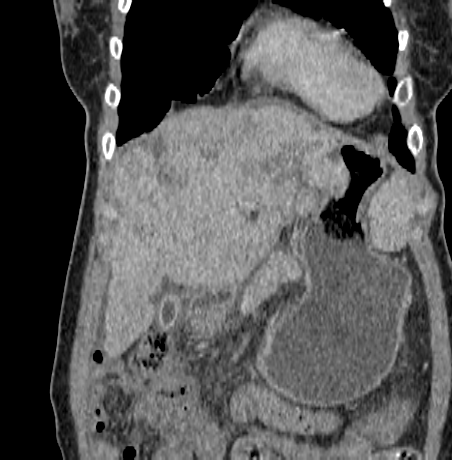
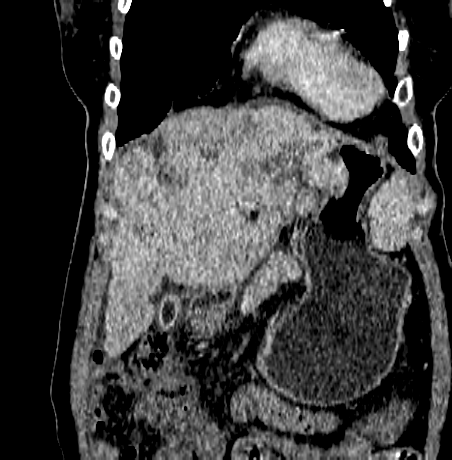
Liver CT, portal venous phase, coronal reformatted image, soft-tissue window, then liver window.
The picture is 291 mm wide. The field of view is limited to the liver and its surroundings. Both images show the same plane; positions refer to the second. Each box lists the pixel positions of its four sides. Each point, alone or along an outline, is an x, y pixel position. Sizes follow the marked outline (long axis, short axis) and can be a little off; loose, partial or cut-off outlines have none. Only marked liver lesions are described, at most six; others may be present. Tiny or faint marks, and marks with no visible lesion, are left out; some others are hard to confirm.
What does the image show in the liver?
There are at least five marked areas on this plane; they are parts of at least four liver lesions. (1a) Lobulated hypoattenuating part, in the left liver lobe, at (278, 166). (2) Hypoattenuating lesion in the liver, at (170, 175). This plane passes near its edge. (3) Oval hypoattenuating focal lesion, 15 x 11 mm, in the left lobe, within left=240, top=115, right=257, bottom=136. (4) Hypoattenuating lesion, in the liver, at (210, 149). (1b) Hypoattenuating part, in the left liver lobe, at (280, 213).
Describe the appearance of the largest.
Part 1a is hypoattenuating to the liver parenchyma by about 25 HU (65 versus 90 HU). It is partially enhancing, ranging from about 35 to 95 HU. It could be a cluster of lesions or two adjacent lesions that have merged.